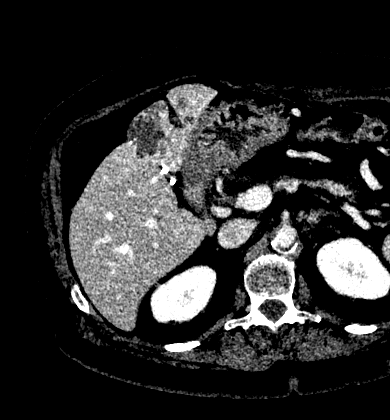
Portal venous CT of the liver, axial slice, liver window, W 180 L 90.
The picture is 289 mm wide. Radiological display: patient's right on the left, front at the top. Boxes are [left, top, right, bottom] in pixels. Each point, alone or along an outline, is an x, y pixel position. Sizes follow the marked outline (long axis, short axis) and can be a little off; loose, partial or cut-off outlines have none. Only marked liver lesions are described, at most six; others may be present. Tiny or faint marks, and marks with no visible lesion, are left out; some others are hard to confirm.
Two marked liver lesions are seen on this slice. (1) Hypoattenuating, poorly enhancing mass, 31 x 27 mm, mostly in the right hepatic lobe, abutting the liver capsule, outline 139,116 147,116 152,118 157,121 164,130 164,136 158,148 152,154 145,154 143,156 139,156 137,154 137,147 129,136 130,125 132,121. (2) Slightly hypoattenuating lesion in the liver, at (176, 98). Lesion 1 is hypoattenuating to the liver parenchyma by about 65 HU (50 versus 115 HU).